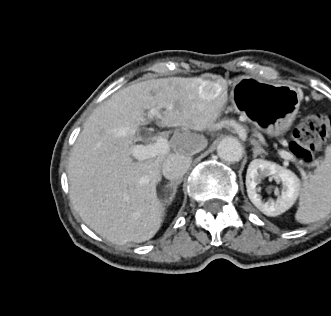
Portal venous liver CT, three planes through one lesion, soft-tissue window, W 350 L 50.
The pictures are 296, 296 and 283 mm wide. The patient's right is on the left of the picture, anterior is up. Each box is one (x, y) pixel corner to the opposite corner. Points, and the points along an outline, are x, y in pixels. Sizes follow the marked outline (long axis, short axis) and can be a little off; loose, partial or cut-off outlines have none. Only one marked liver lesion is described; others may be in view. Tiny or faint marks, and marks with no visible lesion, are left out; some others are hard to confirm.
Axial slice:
Oval hypoattenuating lesion in the liver, about 3.3 x 2.0 cm. It is hypoattenuating to the liver parenchyma by about 25 HU (75 versus 100 HU). Its edge follows 177,133 197,134 202,136 205,141 201,146 192,150 189,153 181,154 177,152 169,144 169,138 172,135.
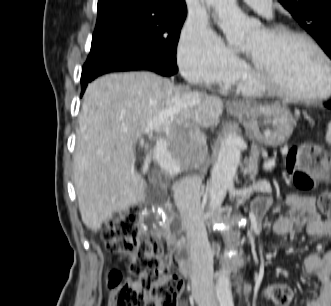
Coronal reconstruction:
Location on the image: (181, 149).
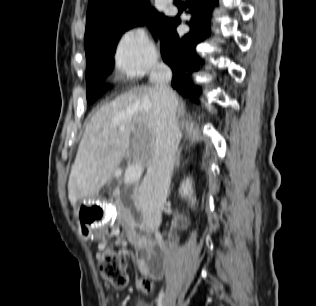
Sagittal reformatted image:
4.2 x 2.0 cm. Its edge follows 141,121 144,121 145,124 147,125 148,127 147,131 149,134 151,134 153,139 154,151 147,167 143,162 136,162 136,159 133,158 133,148 135,147 135,145 132,144 132,139 134,138 136,125 139,125.
Conclusion: Oval hypoattenuating lesion in the liver.